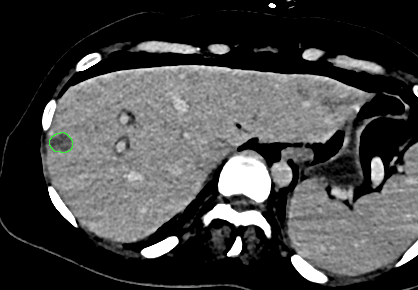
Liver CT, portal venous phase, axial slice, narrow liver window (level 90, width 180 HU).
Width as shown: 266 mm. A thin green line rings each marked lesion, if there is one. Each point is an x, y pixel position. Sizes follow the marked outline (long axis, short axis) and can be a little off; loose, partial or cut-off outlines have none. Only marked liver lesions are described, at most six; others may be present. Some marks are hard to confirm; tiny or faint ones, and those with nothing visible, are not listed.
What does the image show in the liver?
There is a hypoattenuating, poorly enhancing lesion in the right liver lobe, measuring about 14 by 12 mm.
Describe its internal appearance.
Its attenuation is about 60 HU; the adjacent liver is about 100 HU.